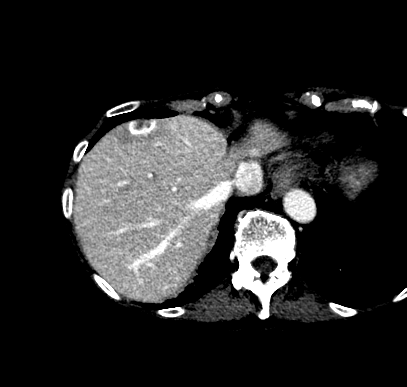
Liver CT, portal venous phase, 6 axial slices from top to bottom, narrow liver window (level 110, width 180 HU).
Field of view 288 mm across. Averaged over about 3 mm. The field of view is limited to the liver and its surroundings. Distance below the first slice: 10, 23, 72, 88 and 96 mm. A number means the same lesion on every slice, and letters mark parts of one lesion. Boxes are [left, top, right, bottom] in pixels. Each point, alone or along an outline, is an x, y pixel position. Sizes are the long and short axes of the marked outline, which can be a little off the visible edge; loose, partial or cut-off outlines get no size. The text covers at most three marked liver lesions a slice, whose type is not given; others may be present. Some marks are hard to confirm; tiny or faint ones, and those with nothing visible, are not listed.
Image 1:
(1) An oval hyperattenuating focal lesion is seen in the right hepatic lobe, anteriorly; it measures about 20 by 11 mm on this slice. Its attenuation is about 145 HU; the adjacent liver is about 120 HU. Location on the image: [128, 119, 155, 134].
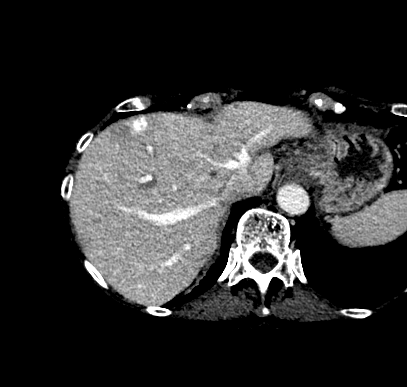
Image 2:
Two marked liver lesions are seen on this slice. (1) Round hyperattenuating focal lesion, 16 by 14 mm, in the right lobe, anteriorly, subcapsular, within [129, 117, 148, 134]. (2) Hypoattenuating focal lesion, 4 mm, in the liver, within [211, 172, 215, 176]. At this size, lesion 2 is too small to characterize. Lesion 1 is hyperattenuating to the liver parenchyma by about 60 HU (180 versus 120 HU).
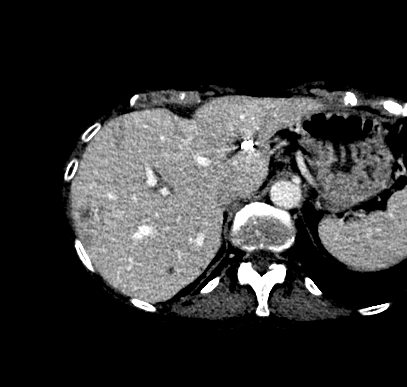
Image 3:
Two marked liver lesions are seen on this slice. (3) 5 mm hypoattenuating lesion in the right hepatic lobe, toward the back, within [167, 267, 173, 273]. (4) Hypoattenuating lesion, in the right hepatic lobe, at (86, 214). It is larger on the slices below. At this size, lesion 3 is too small to characterize.
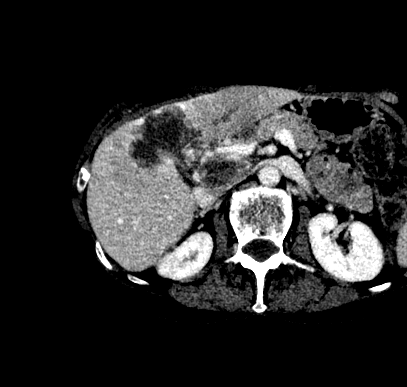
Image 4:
Two marked liver lesions are seen on this slice. (5) Hypoattenuating lesion, 52 by 36 mm, mostly in the right hepatic lobe, within [130, 107, 200, 168]. (6) Hypoattenuating lesion in the liver, at (249, 131). Lesion 5 is hypoattenuating to the liver parenchyma by about 75 HU (50 versus 125 HU). It is partially enhancing, ranging from about 30 to 90 HU.
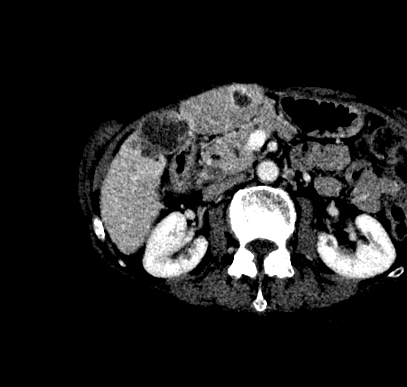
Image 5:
Two marked liver lesions are seen on this slice. (5) Ovoid hypoattenuating mass lesion, 43 by 30 mm, mostly in the right hepatic lobe, within [132, 114, 188, 159]. (7) 13 by 10 mm poorly enhancing, hypoattenuating lesion in the left liver lobe, within [234, 91, 249, 107]. Lesion 5's attenuation is about 50 HU; the adjacent liver is about 130 HU. It enhances only in part, measuring from about 35 to 90 HU.
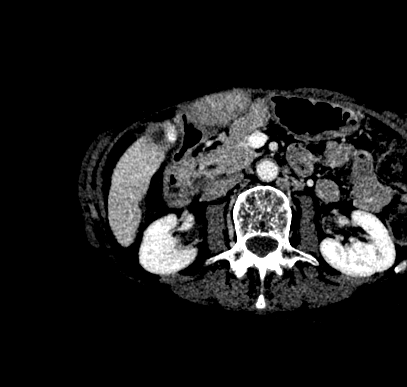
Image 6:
(5) Poorly enhancing, hypoattenuating lesion in the right lobe, toward the front. This slice passes near its lower end. Its attenuation is about 55 HU; the adjacent liver is about 125 HU. Location on the image: (158, 135).
IMPRESSION: These slices show seven marked liver lesions in both lobes.